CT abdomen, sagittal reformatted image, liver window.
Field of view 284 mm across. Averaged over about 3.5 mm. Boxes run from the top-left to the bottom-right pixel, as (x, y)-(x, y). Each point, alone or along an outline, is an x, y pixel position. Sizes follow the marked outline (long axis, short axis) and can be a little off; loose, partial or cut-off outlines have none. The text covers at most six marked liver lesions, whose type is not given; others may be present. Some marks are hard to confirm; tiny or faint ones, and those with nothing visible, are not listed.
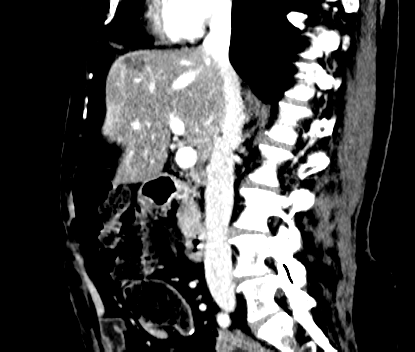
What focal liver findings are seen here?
There is an ovoid hypoattenuating lesion in the left liver lobe, measuring about 14 by 10 mm.
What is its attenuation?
It is hypoattenuating to the liver parenchyma by about 25 HU (75 versus 100 HU).
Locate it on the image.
Outline: (129, 55) (139, 55) (142, 58) (144, 63) (141, 69) (130, 69) (125, 65) (124, 60).